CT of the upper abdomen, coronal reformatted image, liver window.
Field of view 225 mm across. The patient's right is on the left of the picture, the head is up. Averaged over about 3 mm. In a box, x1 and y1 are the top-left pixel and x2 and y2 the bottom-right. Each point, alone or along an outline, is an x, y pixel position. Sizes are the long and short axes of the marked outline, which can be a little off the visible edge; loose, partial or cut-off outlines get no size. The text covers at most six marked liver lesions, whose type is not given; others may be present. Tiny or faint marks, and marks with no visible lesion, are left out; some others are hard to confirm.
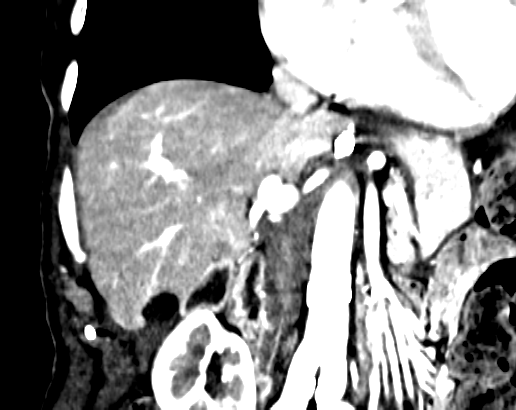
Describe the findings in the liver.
This plane shows a hypoattenuating lesion in the right lobe, about 17 x 14 mm.
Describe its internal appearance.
It is well defined.
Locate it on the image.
Outline: 161,291 176,295 177,313 173,320 164,324 149,324 145,320 143,309 154,295.